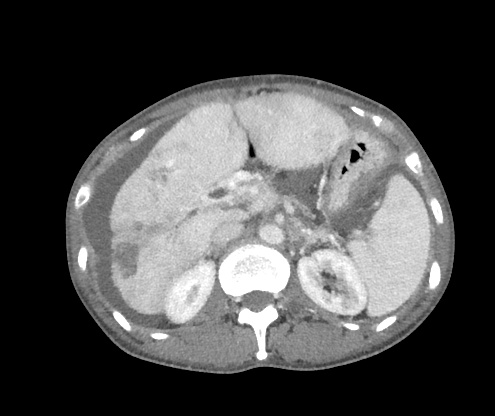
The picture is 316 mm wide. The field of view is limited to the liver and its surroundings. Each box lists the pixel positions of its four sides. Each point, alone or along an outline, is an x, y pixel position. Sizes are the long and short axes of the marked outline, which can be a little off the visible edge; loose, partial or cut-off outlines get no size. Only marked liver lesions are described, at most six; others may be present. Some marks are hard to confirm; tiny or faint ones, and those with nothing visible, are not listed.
Portal venous liver CT, axial slice, soft-tissue window, W 400 L 50.
This slice shows two marked areas that join into one lesion outside it. (1a) 26 x 18 mm ovoid hypoattenuating part in the right lobe, outline (124, 240) (135, 240) (140, 245) (136, 271) (133, 275) (127, 278) (124, 278) (116, 270) (112, 261) (112, 249) (114, 245). (1b) Hypoattenuating part, in the right hepatic lobe, at (125, 229). Part 1a measures about 65 HU against about 150 HU in the liver around it.